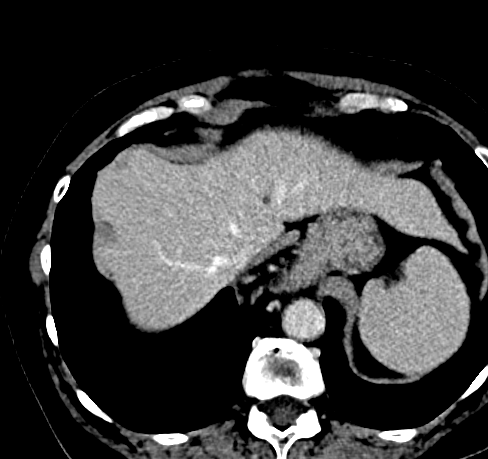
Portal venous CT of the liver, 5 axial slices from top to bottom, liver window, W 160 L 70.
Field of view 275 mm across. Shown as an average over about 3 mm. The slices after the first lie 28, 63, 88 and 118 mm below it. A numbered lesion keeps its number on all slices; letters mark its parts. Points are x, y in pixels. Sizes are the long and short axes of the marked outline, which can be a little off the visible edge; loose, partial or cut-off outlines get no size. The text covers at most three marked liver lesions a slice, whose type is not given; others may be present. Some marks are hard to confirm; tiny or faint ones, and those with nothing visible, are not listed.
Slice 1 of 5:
(1) Hypoattenuating focal lesion in the left lobe, about 6 mm. At this size it is too small to characterize. It lies at (266, 198).
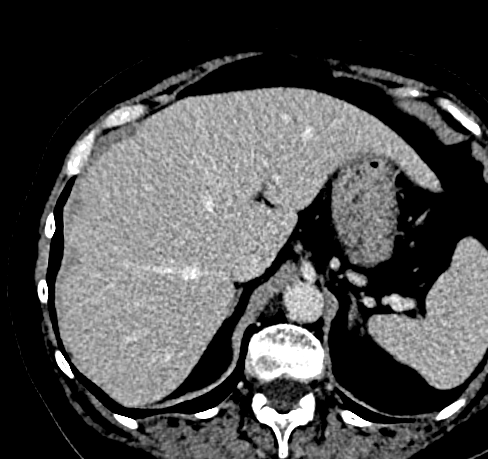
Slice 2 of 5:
No marked lesion here. The liver measures about 90 HU.
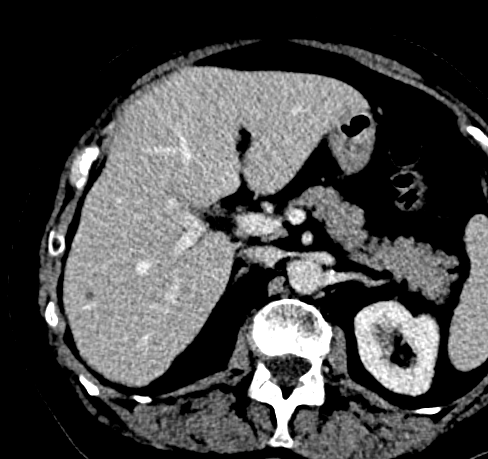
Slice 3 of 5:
(2) This slice shows a hypoattenuating lesion in the right liver lobe, about 6 mm. It is too small to characterize. Location on the image: (89, 295).
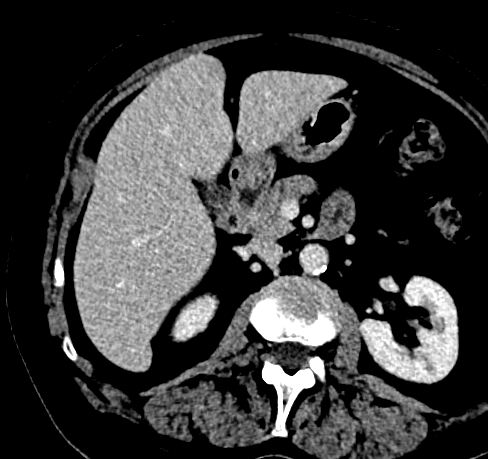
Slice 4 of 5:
No liver lesion is outlined on this slice. The liver measures about 90 HU.
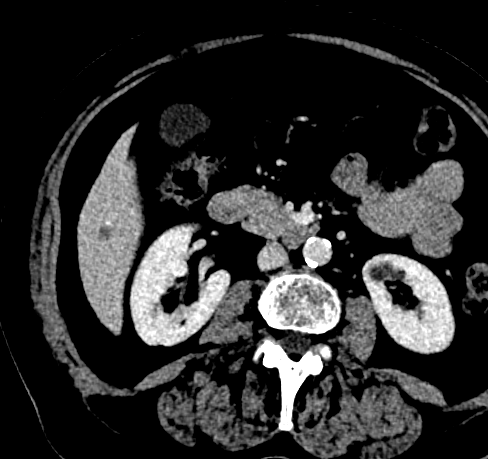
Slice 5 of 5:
(3) This slice shows a hypoattenuating focal lesion in the right liver lobe, about 9 mm. It is too small to characterize. It lies at (105, 233).
Impression: The scan holds three marked liver lesions in both lobes.